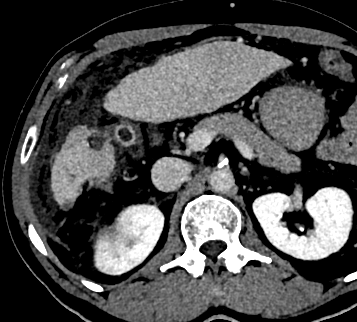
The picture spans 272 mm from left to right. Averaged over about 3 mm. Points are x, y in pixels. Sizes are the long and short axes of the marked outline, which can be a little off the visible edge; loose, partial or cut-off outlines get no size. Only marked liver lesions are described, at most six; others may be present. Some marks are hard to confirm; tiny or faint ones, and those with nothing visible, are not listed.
CT of the upper abdomen with intravenous contrast, portal venous phase, axial image, narrow liver window (level 90, width 200 HU).
On this image: This slice shows a hypoattenuating lesion in the right lobe, about 1.4 x 1.4 cm. It is hypoattenuating to the liver parenchyma by about 65 HU (35 versus 100 HU). Its margin is well defined. Location on the image: (96, 141).
Impression: Hypoattenuating lesion in the right lobe, 1.4 cm on this slice.